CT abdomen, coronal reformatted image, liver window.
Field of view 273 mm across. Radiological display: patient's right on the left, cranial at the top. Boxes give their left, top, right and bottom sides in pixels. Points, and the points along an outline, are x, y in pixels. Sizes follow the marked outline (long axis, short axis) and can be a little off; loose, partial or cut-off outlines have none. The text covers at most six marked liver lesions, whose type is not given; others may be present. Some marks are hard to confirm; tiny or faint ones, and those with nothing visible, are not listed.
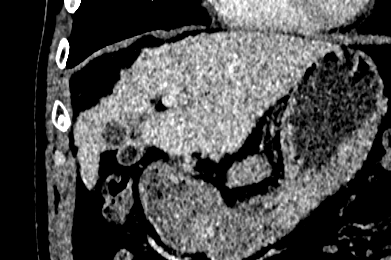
Findings: A rounded hypoattenuating lesion is seen in the right hepatic lobe; it measures about 19 by 18 mm on this plane. It is hypoattenuating to the liver parenchyma by about 55 HU (35 versus 90 HU). Location on the image: left=101, top=120, right=127, bottom=145.
Impression: Rounded hypoattenuating lesion in the right hepatic lobe, up to 1.9 cm here.